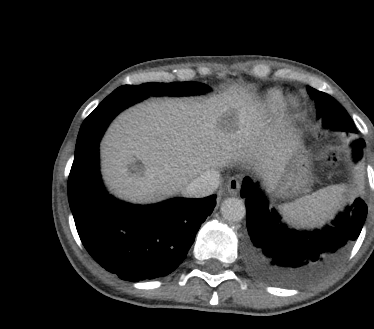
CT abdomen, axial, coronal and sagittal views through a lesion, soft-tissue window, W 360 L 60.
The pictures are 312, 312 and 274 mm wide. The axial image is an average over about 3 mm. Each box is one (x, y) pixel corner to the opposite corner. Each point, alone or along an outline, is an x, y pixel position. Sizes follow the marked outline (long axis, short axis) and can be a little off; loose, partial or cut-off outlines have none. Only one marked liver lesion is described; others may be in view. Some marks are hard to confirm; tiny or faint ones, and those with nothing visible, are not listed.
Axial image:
A rounded hypoattenuating lesion is seen in the left hepatic lobe; it measures about 2.2 x 1.8 cm on this slice. Its attenuation is about 55 HU; the adjacent liver is about 95 HU. Position: (217, 108) to (238, 132).
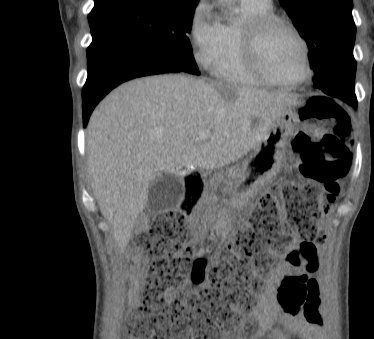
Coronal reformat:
2.1 x 1.7 cm. Position: (216, 80) to (238, 102).
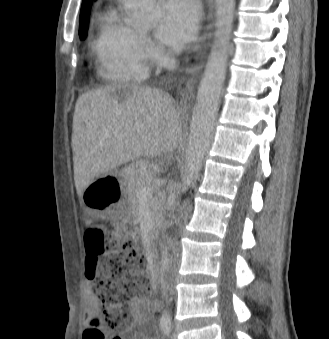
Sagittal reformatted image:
Location on the image: (121, 92).
IMPRESSION: Rounded hypoattenuating lesion in the left hepatic lobe.